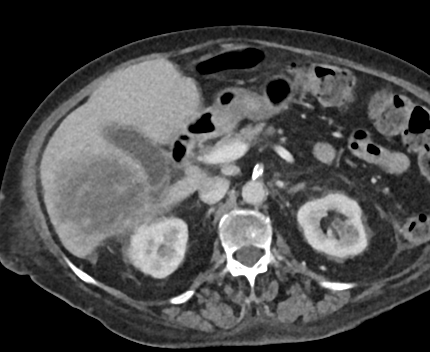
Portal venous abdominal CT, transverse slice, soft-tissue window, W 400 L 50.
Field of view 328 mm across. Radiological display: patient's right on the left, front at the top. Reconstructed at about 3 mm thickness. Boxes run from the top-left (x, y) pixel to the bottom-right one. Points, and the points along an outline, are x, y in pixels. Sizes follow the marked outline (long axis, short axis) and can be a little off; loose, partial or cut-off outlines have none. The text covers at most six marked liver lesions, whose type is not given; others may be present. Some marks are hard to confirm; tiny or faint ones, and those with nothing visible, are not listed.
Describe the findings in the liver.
A large rounded hypoattenuating lesion is seen in the right lobe. This slice passes near its lower end.
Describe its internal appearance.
It measures about 50 HU against about 105 HU in the liver around it. It enhances only in part, measuring from about 25 to 80 HU.
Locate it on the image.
Position: (99, 195).